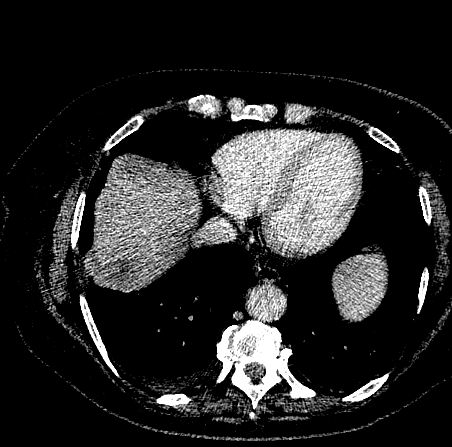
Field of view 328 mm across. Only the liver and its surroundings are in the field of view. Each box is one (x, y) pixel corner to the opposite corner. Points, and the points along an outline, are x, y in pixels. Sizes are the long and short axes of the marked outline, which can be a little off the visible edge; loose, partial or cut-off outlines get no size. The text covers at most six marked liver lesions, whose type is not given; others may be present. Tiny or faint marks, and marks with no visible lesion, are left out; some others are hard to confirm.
CT abdomen with intravenous contrast, portal venous phase, axial slice, liver window, W 180 L 70.
Description: This slice shows at least two marked liver lesions. (1) Hypoattenuating mass, in the liver, abutting the liver capsule, at (150, 174). It is larger on the slices below. (2) Hypoattenuating lesion, in the right hepatic lobe, at (127, 268). This slice passes near its upper end. Lesion 1 measures about 65 HU against about 85 HU in the liver around it.
Impression: Multiple liver lesions.